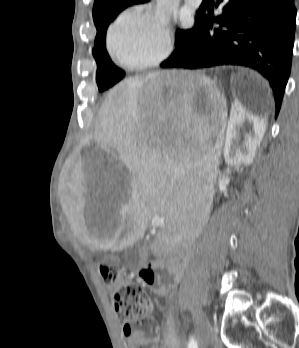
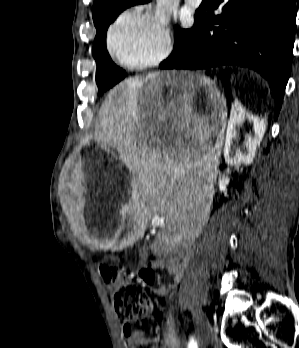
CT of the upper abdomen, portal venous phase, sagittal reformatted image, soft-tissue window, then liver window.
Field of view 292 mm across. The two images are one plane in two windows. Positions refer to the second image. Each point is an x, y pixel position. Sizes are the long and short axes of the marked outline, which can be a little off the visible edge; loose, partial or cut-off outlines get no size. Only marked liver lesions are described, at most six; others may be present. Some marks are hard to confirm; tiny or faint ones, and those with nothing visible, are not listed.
This plane shows three marked areas, which belong to two liver lesions. (1a) 9.6 x 9.2 cm hypoattenuating part in the liver, at (178, 118). (2) Large hypoattenuating lesion, in the liver, at (99, 197). (1b) Hypoattenuating part in the liver, at (119, 97). Part 1a is hypoattenuating to the liver parenchyma by about 30 HU (75 versus 105 HU).